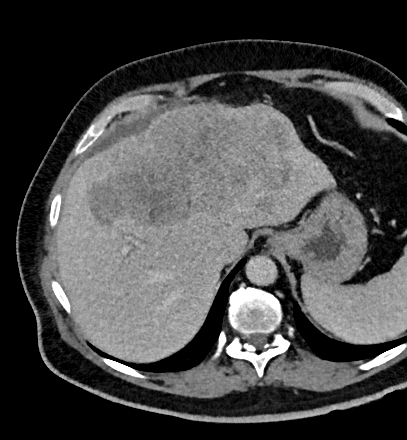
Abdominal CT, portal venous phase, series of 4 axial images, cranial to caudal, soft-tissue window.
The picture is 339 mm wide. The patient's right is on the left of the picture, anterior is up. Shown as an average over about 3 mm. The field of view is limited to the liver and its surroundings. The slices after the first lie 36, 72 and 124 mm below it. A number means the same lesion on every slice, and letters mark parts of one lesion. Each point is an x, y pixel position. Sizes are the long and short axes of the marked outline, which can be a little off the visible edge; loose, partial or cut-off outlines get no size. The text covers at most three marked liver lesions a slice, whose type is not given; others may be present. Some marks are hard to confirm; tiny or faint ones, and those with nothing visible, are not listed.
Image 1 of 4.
(1) Hypoattenuating lesion in the liver, about 181 by 87 mm. It is hypoattenuating to the liver parenchyma by about 25 HU (70 versus 95 HU).
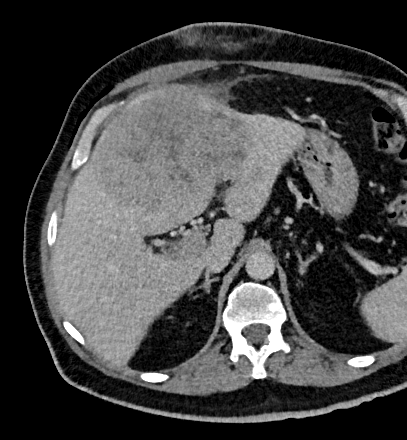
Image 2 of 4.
(1) Hypoattenuating lesion in the liver, about 127 by 87 mm. It is hypoattenuating to the liver parenchyma by about 25 HU (70 versus 95 HU).
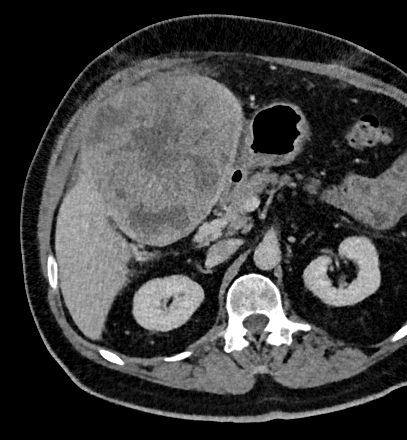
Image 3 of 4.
(1) This slice shows a rounded hypoattenuating lesion in the liver, subcapsular, about 148 by 128 mm. Its attenuation is about 60 HU; the adjacent liver is about 100 HU. It is partially enhancing, ranging from about 20 to 90 HU.
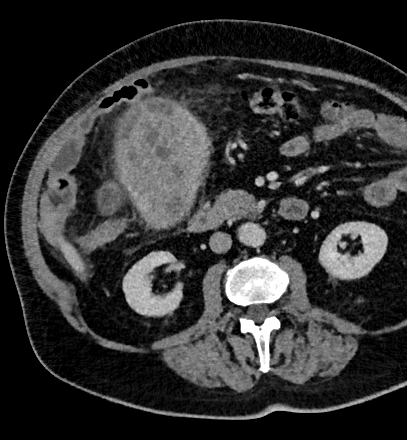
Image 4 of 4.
(1) Mass in the liver, about 105 by 75 mm. It enhances only in part, measuring from about 30 to 90 HU.
IMPRESSION: These slices show one marked liver lesion in both lobes. It has a longest axial diameter of 182 mm over all slices, spans 179 mm from top to bottom and holds about 1,700 mL.